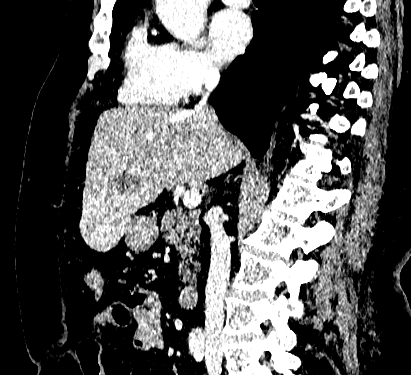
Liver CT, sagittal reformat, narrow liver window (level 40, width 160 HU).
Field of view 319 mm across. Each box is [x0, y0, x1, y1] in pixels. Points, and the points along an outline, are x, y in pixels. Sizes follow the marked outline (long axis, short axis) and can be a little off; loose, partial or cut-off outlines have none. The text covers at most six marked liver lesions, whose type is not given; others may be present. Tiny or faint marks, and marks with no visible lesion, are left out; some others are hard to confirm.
{"findings": "Rounded hypoattenuating lesion in the left liver lobe, about 2.1 x 1.8 cm.", "appearance": "It measures about 40 HU against about 80 HU in the liver around it.", "position": "[114, 172, 139, 196].", "impression": "Rounded hypoattenuating lesion, 2.1 cm, in the left liver lobe."}